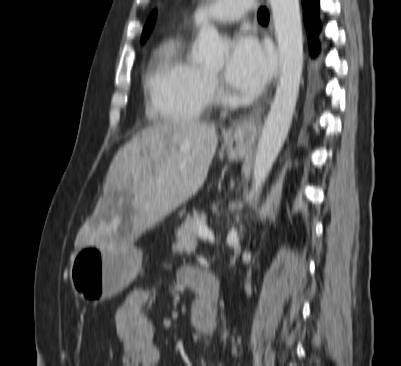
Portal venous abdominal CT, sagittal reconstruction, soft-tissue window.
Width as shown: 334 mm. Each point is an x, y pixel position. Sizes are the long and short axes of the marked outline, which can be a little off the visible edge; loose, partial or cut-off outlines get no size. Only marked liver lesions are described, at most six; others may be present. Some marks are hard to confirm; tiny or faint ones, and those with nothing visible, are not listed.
There is a large hypoattenuating mass in the left hepatic lobe. It is hypoattenuating to the liver parenchyma by about 25 HU (55 versus 80 HU). It is partially enhancing, ranging from about 15 to 85 HU. It could be a cluster of lesions or two adjacent lesions that have merged. Position: (116, 214).